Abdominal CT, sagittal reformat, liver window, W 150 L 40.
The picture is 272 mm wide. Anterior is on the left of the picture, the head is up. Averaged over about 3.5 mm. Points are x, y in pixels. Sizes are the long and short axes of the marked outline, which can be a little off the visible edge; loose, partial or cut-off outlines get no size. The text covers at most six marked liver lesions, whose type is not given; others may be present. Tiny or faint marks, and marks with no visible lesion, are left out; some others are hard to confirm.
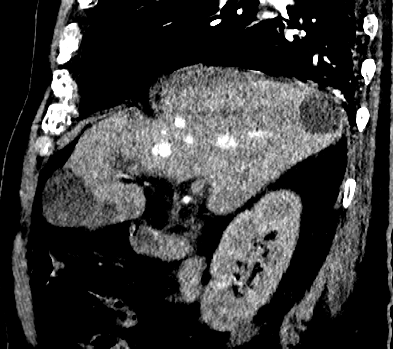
Findings: There are three marked areas on this plane; they are parts of two liver lesions. (1a) Lobulated hypoattenuating part in the liver, 56 by 39 mm overall, at (67, 202). (2) 31 by 29 mm round hypoattenuating lesion in the right lobe, posteriorly, at (319, 113). (1b) Hypoattenuating part, in the liver, at (118, 163). Part 1a measures about 10 HU against about 40 HU in the liver around it. Its outline is notched, as when neighboring lesions touch.
IMPRESSION: Multiple liver lesions, up to 5.6 cm here. All are hypoattenuating to the liver.